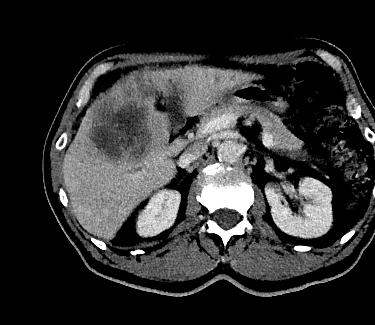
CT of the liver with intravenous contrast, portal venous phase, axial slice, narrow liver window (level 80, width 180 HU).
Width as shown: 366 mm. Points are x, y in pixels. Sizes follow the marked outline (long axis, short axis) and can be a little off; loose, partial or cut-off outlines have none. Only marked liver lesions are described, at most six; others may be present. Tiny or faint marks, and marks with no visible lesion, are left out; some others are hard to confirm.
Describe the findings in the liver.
This slice shows a large lobulated hypoattenuating, poorly enhancing lesion in the right liver lobe. This slice passes near its lower end.
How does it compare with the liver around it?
It measures about 50 HU against about 85 HU in the liver around it. It could be a cluster of lesions or two adjacent lesions that have merged.
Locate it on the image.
It lies at (121, 132).